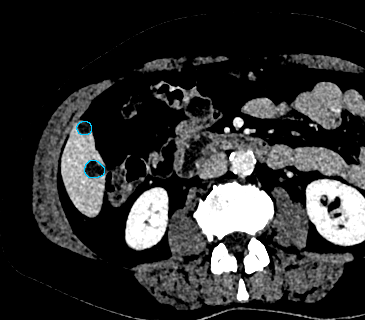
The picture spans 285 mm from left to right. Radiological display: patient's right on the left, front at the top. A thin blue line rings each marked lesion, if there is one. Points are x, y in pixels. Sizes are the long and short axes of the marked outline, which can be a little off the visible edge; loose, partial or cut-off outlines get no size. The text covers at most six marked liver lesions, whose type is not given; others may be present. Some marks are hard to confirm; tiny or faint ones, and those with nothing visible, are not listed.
CT of the liver, portal venous phase, axial slice, liver window, W 150 L 80.
Description: This slice shows two marked liver lesions. (1) 1.5 x 1.3 cm round hypoattenuating lesion in the right hepatic lobe, at (93, 169). (2) 1.1 x 1.0 cm rounded hypoattenuating lesion in the right hepatic lobe, at (84, 128). Lesion 1 is hypoattenuating to the liver parenchyma by about 95 HU (15 versus 110 HU). Its margin is well defined.
Impression: Two liver lesions in the right lobe, the largest 1.5 cm on this slice.